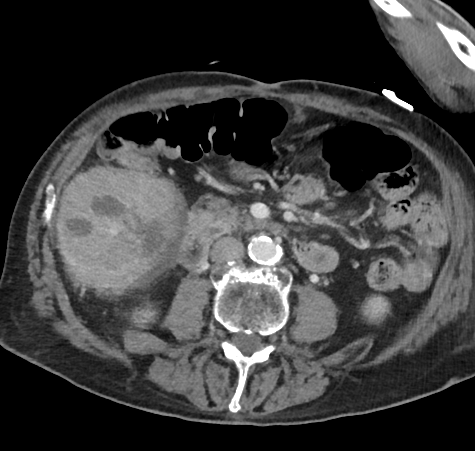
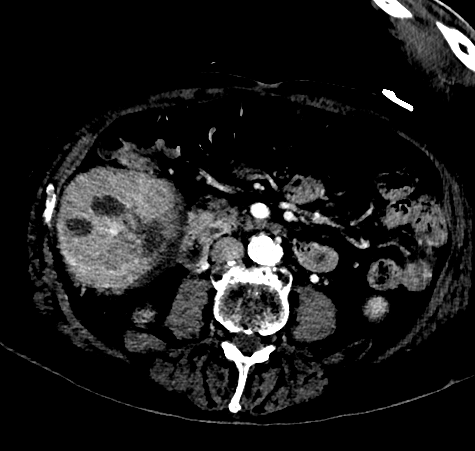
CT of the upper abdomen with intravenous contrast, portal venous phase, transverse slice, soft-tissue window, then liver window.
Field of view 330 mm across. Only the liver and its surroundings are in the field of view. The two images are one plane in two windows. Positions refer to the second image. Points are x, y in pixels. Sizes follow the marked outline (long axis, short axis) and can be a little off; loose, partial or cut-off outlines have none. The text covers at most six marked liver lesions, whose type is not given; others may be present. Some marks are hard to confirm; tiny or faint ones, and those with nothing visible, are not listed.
{"findings": "A lesion is seen mostly in the right hepatic lobe; it measures about 91 by 84 mm on this slice.", "appearance": "It enhances only in part, measuring from about 30 to 100 HU.", "impression": "Lesion, 9.1 cm, mostly in the right hepatic lobe."}